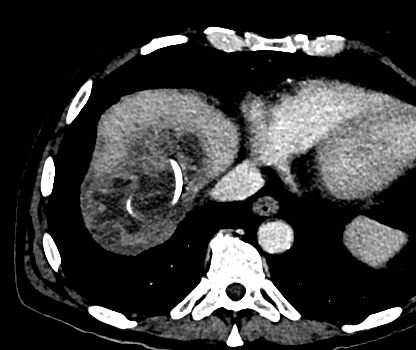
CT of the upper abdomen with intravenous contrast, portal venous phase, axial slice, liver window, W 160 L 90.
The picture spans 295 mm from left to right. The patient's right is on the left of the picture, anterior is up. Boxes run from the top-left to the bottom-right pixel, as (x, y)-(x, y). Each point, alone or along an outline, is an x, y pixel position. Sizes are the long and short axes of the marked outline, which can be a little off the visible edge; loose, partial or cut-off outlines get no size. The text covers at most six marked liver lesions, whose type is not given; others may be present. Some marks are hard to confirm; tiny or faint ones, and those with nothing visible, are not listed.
This slice shows a large hypoattenuating mass lesion mainly in the right lobe. It is hypoattenuating to the liver parenchyma by about 45 HU (55 versus 100 HU). Its attenuation is heterogeneous, from about 25 to 100 HU. A markedly hyperattenuating focus of over 1000 HU lies within it at (179, 181). Position: (149, 188).